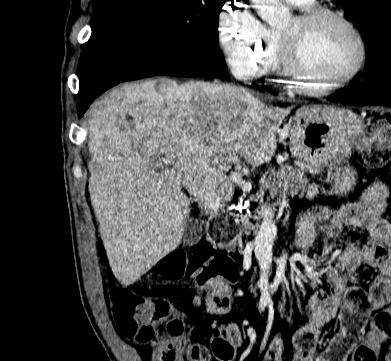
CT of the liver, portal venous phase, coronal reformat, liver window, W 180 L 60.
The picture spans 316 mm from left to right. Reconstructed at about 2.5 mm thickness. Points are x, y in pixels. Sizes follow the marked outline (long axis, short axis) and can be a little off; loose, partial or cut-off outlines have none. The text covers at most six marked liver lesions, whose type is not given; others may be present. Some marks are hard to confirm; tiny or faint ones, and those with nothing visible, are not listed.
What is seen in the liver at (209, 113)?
Large slightly hypoattenuating mass mainly in the left lobe. Its attenuation is about 70 HU; the adjacent liver is about 80 HU. It could be a cluster of lesions or two adjacent lesions that have merged.
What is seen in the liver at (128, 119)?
Hypoattenuating focal lesion in the right lobe.